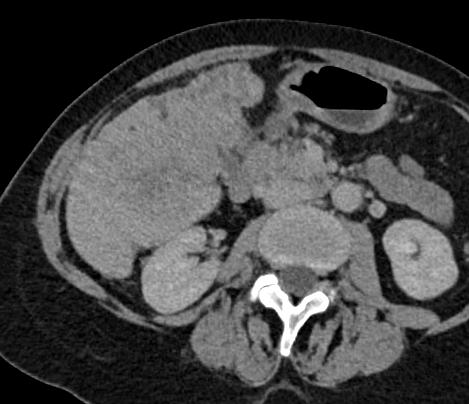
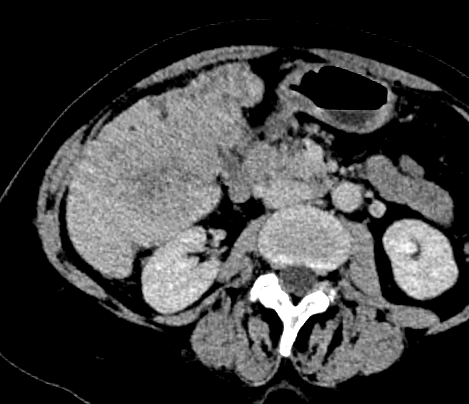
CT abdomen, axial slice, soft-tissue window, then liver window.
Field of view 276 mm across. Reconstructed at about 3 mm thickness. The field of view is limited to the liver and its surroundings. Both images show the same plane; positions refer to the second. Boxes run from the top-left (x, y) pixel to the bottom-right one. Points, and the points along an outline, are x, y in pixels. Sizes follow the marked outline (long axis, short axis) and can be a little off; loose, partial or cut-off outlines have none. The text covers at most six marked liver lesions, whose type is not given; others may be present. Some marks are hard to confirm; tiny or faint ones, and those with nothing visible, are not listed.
FINDINGS: A faintly hypoattenuating lesion is seen in the right hepatic lobe. It is larger on the slices above. Its attenuation is about 60 HU; the adjacent liver is about 75 HU. Position: (160, 191).
IMPRESSION: Faintly hypoattenuating lesion in the right hepatic lobe.